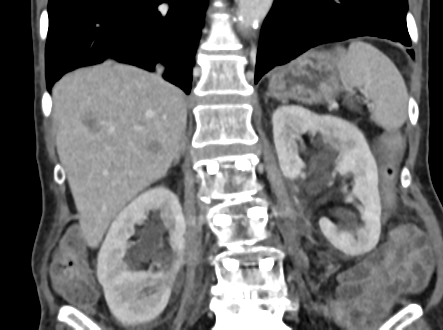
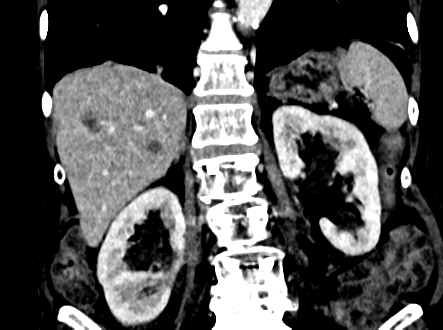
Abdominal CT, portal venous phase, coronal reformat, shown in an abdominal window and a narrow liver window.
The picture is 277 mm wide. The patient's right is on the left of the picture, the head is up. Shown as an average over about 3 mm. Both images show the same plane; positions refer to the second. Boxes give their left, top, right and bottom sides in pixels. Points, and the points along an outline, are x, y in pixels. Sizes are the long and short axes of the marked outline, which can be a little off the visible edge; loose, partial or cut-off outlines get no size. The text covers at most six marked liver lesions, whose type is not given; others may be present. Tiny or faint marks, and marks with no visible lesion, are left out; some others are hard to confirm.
Findings: Two focal liver lesions are marked on this plane. (1) Oval hypoattenuating, poorly enhancing lesion, 13 x 9 mm, in the right lobe, outline (86, 114) (91, 114) (97, 118) (99, 129) (95, 132) (87, 129) (86, 126) (82, 124) (82, 118). (2) 9 mm hypoattenuating lesion in the right lobe, outline (151, 141) (157, 141) (160, 144) (160, 149) (156, 153) (152, 153) (147, 149) (147, 146). Lesion 1 is hypoattenuating to the liver parenchyma by about 45 HU (60 versus 105 HU).
Conclusion: Two liver lesions in the right lobe, the largest 1.3 cm on this plane.